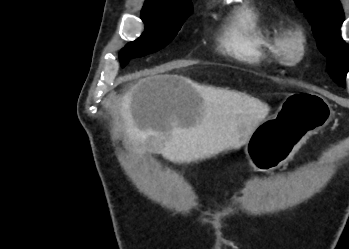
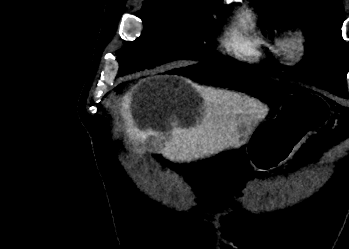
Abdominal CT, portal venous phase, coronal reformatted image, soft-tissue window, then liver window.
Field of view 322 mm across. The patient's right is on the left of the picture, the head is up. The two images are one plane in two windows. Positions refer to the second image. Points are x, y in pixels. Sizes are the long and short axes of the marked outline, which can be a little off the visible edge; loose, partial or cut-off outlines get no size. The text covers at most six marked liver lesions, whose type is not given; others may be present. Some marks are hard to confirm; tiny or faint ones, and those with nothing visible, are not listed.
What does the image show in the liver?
This plane shows three marked liver lesions. (1) Poorly enhancing, hypoattenuating lesion, 69 by 68 mm, in the liver, at (159, 104). (2) Hypoattenuating lesion in the left liver lobe, at (242, 126). (3) Hypoattenuating lesion, in the left liver lobe, at (242, 137).
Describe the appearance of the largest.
Lesion 1's attenuation is about 40 HU; the adjacent liver is about 110 HU.